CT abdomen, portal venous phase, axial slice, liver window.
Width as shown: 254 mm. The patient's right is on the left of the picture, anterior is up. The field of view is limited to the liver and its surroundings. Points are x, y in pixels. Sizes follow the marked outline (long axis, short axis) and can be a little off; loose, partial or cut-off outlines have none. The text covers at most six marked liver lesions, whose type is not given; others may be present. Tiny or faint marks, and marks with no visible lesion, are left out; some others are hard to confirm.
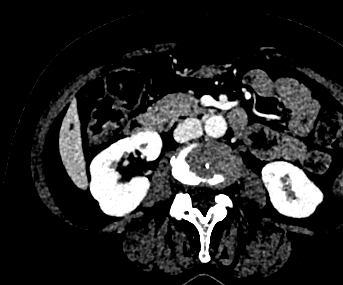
Findings: Hypoattenuating lesion in the right lobe. It is larger on the slices below. Position: (71, 126).
Impression: Hypoattenuating lesion in the right lobe.